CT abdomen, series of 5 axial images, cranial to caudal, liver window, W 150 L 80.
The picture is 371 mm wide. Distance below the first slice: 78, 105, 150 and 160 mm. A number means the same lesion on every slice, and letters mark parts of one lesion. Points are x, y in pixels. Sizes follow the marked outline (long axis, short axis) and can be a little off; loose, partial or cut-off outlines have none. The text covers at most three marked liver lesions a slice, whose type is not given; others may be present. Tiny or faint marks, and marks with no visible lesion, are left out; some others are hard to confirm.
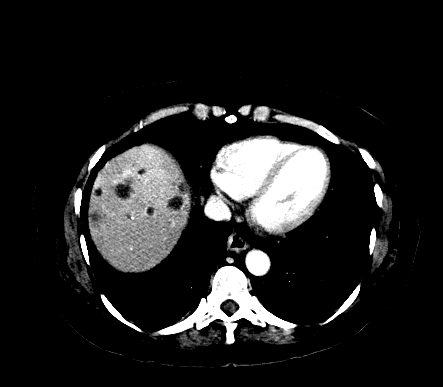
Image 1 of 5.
Seven marked liver lesions are seen on this slice. (1) 15 by 14 mm rounded hypoattenuating lesion in the right hepatic lobe, at (124, 190). (2) 13 by 11 mm hypoattenuating lesion in the liver, at (175, 203). (3) Hypoattenuating focal lesion, in the right lobe, at (95, 216). It is larger on the slices below. Lesion 1 is hypoattenuating to the liver parenchyma by about 85 HU (20 versus 105 HU). It is well defined.
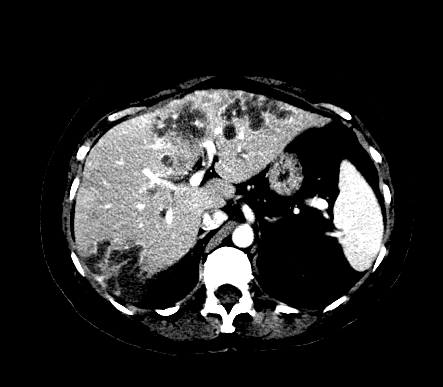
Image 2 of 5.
There are at least six marked areas on this slice; they are parts of at least five liver lesions. (4) 60 by 51 mm hypoattenuating lesion in the right liver lobe, posteriorly, at (117, 271). (5a) Large hypoattenuating part in the left hepatic lobe, subcapsular, at (261, 112). (5b) 47 by 37 mm hypoattenuating part mainly in the left lobe, at (187, 122). Lesion 4 is hypoattenuating to the liver parenchyma by about 65 HU (30 versus 95 HU). It is heterogeneous, ranging from about 10 to 85 HU.
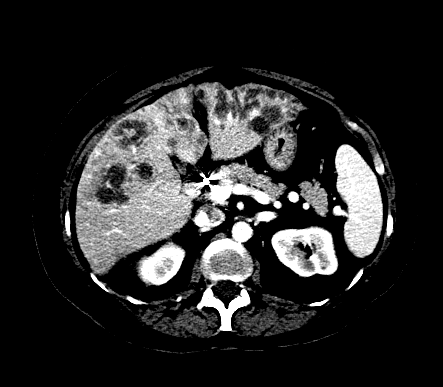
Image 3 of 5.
One marked liver lesion appears as four separate parts on this slice. (5a) 93 by 43 mm hypoattenuating part in the left lobe, at (263, 108). (5b) Large lobulated hypoattenuating part in the right lobe, at (111, 186). (5c) Hypoattenuating part, in the liver, at (180, 116). Part 5a measures about 60 HU against about 105 HU in the liver around it. Its attenuation is heterogeneous, from about 20 to 115 HU.
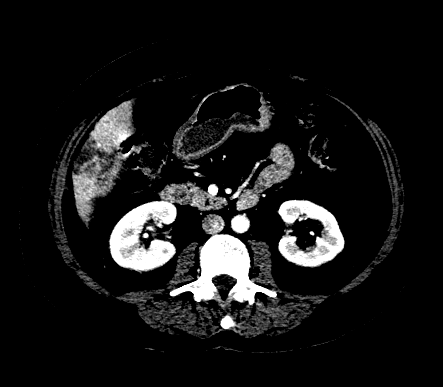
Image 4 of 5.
(5) There is a hypoattenuating lesion in the right lobe, subcapsular. This slice passes near its lower end. It measures about 55 HU against about 105 HU in the liver around it. Its attenuation is heterogeneous, from about 20 to 90 HU. It lies at (95, 163).
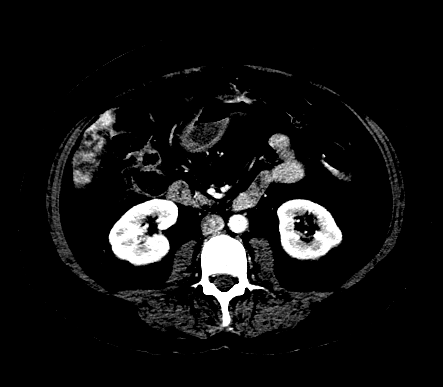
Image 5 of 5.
(5) A mass is seen in the right hepatic lobe, subcapsular. This slice passes near its lower end. Its attenuation is heterogeneous, from about 20 to 95 HU. It lies at (88, 155).
Summary: More than 15 liver lesions are marked in the scan in both lobes.